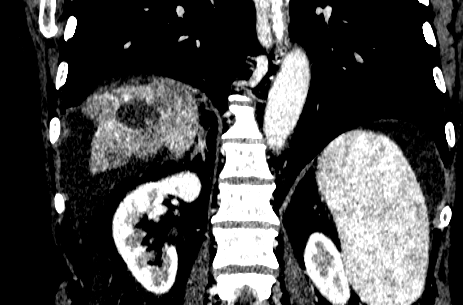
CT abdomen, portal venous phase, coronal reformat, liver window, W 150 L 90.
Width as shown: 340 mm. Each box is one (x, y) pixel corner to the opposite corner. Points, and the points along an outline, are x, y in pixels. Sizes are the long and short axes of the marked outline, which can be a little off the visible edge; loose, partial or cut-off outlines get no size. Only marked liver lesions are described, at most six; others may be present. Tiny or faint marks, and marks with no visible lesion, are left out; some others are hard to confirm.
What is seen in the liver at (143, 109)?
Large hypoattenuating lesion in the right liver lobe.
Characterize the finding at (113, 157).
Hypoattenuating lesion in the right liver lobe.